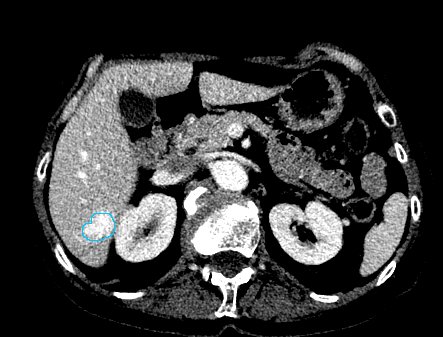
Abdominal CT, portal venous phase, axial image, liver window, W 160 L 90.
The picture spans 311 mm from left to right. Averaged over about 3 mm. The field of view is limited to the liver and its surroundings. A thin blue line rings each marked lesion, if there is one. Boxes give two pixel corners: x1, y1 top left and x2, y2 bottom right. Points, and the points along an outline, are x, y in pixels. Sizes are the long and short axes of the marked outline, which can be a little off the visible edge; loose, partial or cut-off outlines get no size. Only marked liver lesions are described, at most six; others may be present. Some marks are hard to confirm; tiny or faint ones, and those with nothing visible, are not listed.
Description: Hyperattenuating lesion in the right lobe, posteriorly, about 2.3 x 1.8 cm. It is hyperattenuating to the liver parenchyma by about 45 HU (160 versus 115 HU).
IMPRESSION: Hyperattenuating lesion in the right lobe, up to 2.3 cm here.